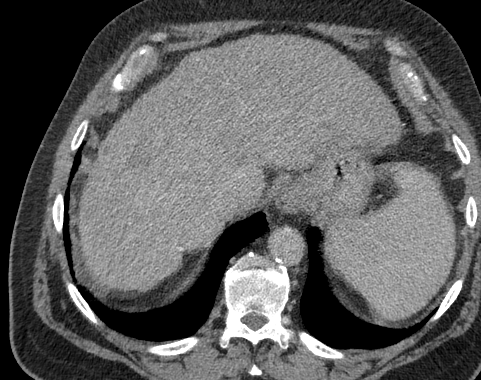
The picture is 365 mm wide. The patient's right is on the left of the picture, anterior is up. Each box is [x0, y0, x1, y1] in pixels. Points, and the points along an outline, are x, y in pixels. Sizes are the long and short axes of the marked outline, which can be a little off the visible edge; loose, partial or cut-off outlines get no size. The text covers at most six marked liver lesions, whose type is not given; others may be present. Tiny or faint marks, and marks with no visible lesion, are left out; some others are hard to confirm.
CT of the liver, portal venous phase, transverse slice, abdominal window (level 40, width 400 HU).
A round hypoattenuating focal lesion is seen in the right hepatic lobe; it measures about 20 by 19 mm on this slice. Its attenuation is about 55 HU; the adjacent liver is about 75 HU. Location on the image: [126, 147, 151, 170].